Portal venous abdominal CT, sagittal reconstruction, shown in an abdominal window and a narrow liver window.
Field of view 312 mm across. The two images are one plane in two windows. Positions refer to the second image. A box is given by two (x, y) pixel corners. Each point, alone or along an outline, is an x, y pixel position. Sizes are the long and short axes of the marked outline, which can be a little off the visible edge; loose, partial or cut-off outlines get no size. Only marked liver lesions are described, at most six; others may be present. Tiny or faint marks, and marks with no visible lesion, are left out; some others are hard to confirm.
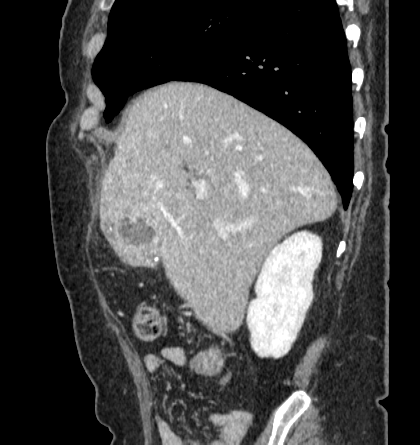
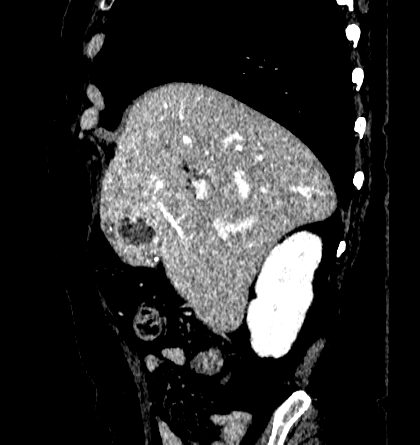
Two focal liver lesions are marked on this plane. (1) 2.8 x 2.2 cm hypoattenuating, poorly enhancing lesion in the right liver lobe, toward the front, within (118, 217)-(154, 246). (2) Hypoattenuating focal lesion, in the liver, at (108, 224). Lesion 1 measures about 55 HU against about 115 HU in the liver around it. It is well defined.